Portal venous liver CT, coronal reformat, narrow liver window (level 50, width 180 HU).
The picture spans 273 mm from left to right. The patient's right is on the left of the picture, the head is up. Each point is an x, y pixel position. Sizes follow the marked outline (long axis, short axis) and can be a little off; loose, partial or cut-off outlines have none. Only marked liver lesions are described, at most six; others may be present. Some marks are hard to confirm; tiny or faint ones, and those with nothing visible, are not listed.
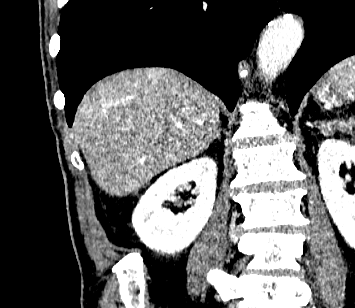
Findings: Hyperattenuating lesion in the right hepatic lobe, about 14 x 11 mm. It is hyperattenuating to the liver parenchyma by about 25 HU (100 versus 75 HU). Position: (151, 73).
Summary: Hyperattenuating lesion, 1.4 cm, in the right hepatic lobe.